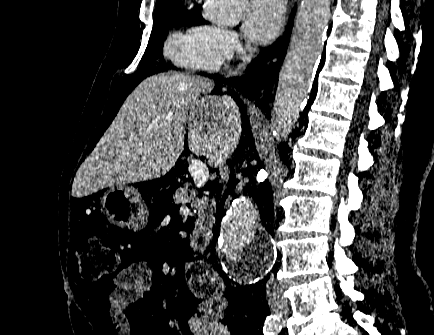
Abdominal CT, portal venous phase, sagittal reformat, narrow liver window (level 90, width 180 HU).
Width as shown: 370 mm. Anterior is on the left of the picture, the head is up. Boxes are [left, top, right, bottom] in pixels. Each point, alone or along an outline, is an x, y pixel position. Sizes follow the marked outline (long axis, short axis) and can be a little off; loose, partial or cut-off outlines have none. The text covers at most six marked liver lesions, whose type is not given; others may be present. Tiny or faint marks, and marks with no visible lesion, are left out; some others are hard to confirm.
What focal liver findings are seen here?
There is a round hypoattenuating lesion in the left hepatic lobe, measuring about 38 x 33 mm.
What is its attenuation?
It measures about 80 HU against about 100 HU in the liver around it.
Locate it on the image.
Location on the image: [190, 95, 230, 134].